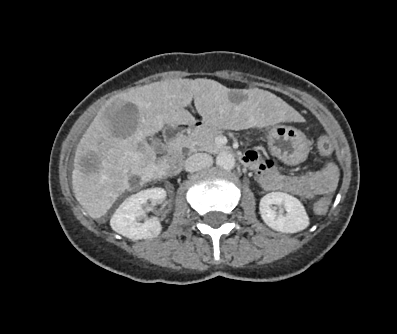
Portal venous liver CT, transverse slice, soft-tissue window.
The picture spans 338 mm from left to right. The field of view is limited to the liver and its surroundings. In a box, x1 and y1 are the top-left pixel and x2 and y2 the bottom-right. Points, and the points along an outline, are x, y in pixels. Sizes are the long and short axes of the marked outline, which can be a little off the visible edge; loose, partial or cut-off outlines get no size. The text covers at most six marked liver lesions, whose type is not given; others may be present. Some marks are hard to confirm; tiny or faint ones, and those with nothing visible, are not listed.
Findings: This slice shows five marked areas, which belong to four liver lesions. (1a) Rounded poorly enhancing, hypoattenuating part, 34 x 32 mm, in the right liver lobe, toward the front, within x1=102 y1=100 x2=139 y2=138. (2) 20 x 19 mm poorly enhancing, hypoattenuating focal lesion in the right liver lobe, within x1=78 y1=152 x2=100 y2=174. (3) 16 x 13 mm hypoattenuating lesion in the left liver lobe, subcapsular, within x1=228 y1=89 x2=246 y2=103. (4) Round hypoattenuating focal lesion, 12 x 11 mm, in the right lobe, within x1=128 y1=175 x2=139 y2=186. (1b) 11 x 9 mm hypoattenuating part in the right liver lobe, within x1=136 y1=142 x2=147 y2=153. Part 1a is hypoattenuating to the liver parenchyma by about 55 HU (45 versus 100 HU).
Impression: Multiple liver lesions in both lobes, up to 3.4 cm here. All are hypoattenuating to the liver.